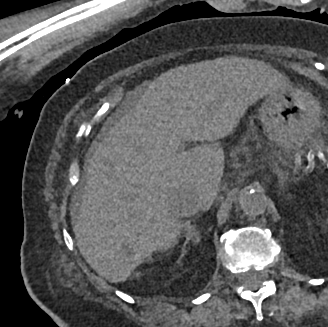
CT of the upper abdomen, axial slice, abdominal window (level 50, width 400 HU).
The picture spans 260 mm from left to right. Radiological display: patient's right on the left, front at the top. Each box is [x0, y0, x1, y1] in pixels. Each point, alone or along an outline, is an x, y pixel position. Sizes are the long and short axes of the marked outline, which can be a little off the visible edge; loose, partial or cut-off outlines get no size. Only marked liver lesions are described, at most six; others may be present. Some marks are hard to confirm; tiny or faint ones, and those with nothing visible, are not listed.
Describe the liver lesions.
There is a hypoattenuating focal lesion in the right liver lobe, posteriorly. This slice passes near its lower end.
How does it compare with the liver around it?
It is hypoattenuating to the liver parenchyma by about 35 HU (15 versus 50 HU).
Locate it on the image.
Position: (127, 251).